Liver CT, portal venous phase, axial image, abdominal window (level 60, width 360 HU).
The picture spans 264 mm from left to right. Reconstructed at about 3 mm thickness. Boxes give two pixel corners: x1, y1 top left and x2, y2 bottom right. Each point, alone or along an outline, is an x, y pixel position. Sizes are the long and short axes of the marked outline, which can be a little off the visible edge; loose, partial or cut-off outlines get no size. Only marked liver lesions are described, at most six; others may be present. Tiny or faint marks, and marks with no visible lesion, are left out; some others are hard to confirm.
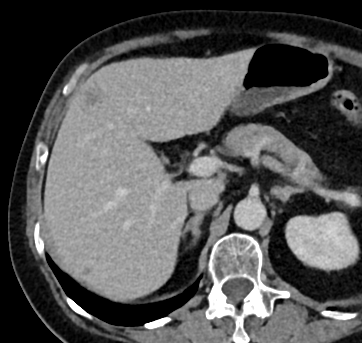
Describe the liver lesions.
Two marked liver lesions are seen on this slice. (1) 1.7 x 1.5 cm rounded hypoattenuating focal lesion in the right lobe, anteriorly, within x1=83 y1=85 x2=104 y2=105. (2) 0.6 cm hypoattenuating lesion in the right lobe, posteriorly, within x1=83 y1=267 x2=91 y2=274. At this size, lesion 2 is too small to characterize.
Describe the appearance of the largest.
Lesion 1's attenuation is about 70 HU; the adjacent liver is about 100 HU.